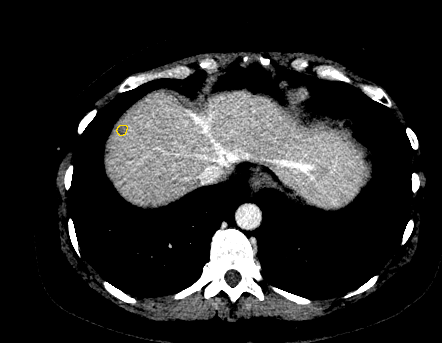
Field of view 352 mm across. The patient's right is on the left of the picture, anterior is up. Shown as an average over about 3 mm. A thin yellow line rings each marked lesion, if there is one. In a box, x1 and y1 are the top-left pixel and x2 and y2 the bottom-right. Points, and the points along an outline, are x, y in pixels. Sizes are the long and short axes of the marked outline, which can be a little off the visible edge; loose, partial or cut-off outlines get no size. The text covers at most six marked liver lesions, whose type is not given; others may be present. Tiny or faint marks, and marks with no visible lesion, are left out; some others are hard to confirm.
CT of the upper abdomen with intravenous contrast, portal venous phase, axial slice, liver window, W 160 L 90.
{"findings": "Hypoattenuating focal lesion in the right lobe, anteriorly, about 0.8 cm. At this size it is too small to characterize.", "impression": "Hypoattenuating focal lesion in the right lobe, 8 mm on this slice."}